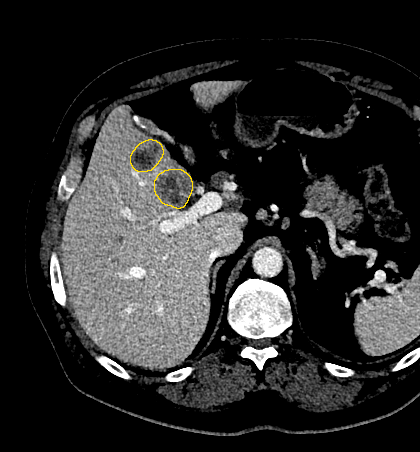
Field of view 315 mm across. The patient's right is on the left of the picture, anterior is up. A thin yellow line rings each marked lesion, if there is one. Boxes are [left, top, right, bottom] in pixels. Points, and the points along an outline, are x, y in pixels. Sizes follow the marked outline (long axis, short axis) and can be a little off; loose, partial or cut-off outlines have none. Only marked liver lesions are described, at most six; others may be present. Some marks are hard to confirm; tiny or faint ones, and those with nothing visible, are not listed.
Portal venous liver CT, axial image, liver window, W 200 L 100.
This slice shows two marked areas that join into one lesion outside it. (1a) 30 by 28 mm round hypoattenuating part in the liver, at (173, 187). (1b) Oval hypoattenuating part, 26 by 19 mm, in the liver, at (146, 156). Part 1a's attenuation is about 70 HU; the adjacent liver is about 115 HU.